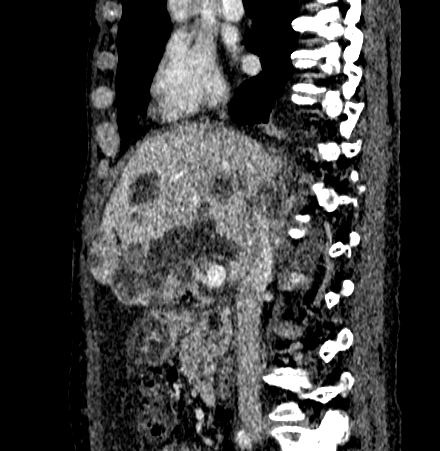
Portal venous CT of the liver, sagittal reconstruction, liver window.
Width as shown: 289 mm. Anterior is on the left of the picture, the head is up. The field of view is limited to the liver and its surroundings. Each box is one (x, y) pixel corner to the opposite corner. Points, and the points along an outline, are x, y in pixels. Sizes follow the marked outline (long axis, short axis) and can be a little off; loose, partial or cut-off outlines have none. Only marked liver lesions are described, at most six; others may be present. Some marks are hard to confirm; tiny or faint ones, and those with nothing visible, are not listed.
On this image: This plane shows at least six marked areas that join into one lesion outside it. (1a) Hypoattenuating part, 106 by 44 mm overall, in the liver, outline 217,174 230,178 233,191 225,200 209,197 208,215 219,235 236,242 236,260 212,264 193,284 174,282 157,302 122,298 112,282 119,248 135,242 145,247 171,227 188,224 199,192. (1b) Hypoattenuating part in the liver, at (274, 197). (1c) Hypoattenuating, poorly enhancing part, 26 by 20 mm, in the left liver lobe, within (128, 172) to (159, 205). (1d) Hypoattenuating part in the left hepatic lobe, at (101, 242). (1e) Rounded hypoattenuating part, 10 by 9 mm, in the left liver lobe, within (90, 253) to (103, 266). (1f) Hypoattenuating part, 5 mm, in the left hepatic lobe, within (132, 213) to (138, 220). Part 1a's attenuation is about 55 HU; the adjacent liver is about 110 HU. It is partially enhancing, ranging from about 25 to 100 HU. It could be a cluster of lesions or two adjacent lesions that have merged.